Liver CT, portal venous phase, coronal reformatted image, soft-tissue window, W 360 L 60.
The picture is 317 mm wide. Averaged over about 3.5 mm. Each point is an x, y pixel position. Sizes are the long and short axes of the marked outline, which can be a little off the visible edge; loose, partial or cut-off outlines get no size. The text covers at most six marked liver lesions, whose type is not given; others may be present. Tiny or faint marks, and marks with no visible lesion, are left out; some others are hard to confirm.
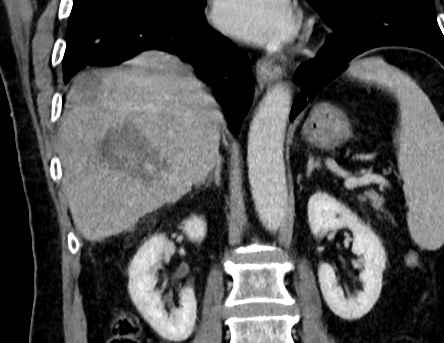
This plane shows two marked liver lesions. (1) 5.5 x 3.8 cm poorly enhancing, hypoattenuating mass in the right hepatic lobe, at (124, 149). (2) Round hypoattenuating, poorly enhancing lesion, 2.7 x 2.4 cm, in the right liver lobe, at (89, 86). Lesion 1 measures about 45 HU against about 85 HU in the liver around it.